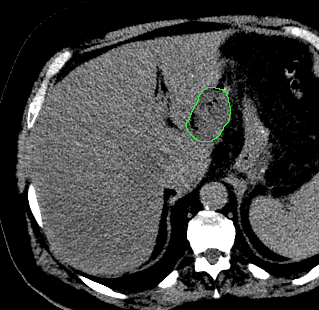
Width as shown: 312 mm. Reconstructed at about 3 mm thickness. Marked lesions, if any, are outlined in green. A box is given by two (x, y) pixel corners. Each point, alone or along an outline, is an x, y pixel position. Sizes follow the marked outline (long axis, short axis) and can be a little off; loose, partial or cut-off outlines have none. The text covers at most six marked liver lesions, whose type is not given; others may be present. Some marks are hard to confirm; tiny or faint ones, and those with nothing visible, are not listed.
CT of the liver, axial image, narrow liver window (level 40, width 200 HU).
On this image: Oval focal lesion in the left liver lobe, about 53 x 35 mm. Its attenuation is heterogeneous, from about -40 to 30 HU.
IMPRESSION: Oval focal lesion in the left liver lobe, 5.3 cm on this slice.